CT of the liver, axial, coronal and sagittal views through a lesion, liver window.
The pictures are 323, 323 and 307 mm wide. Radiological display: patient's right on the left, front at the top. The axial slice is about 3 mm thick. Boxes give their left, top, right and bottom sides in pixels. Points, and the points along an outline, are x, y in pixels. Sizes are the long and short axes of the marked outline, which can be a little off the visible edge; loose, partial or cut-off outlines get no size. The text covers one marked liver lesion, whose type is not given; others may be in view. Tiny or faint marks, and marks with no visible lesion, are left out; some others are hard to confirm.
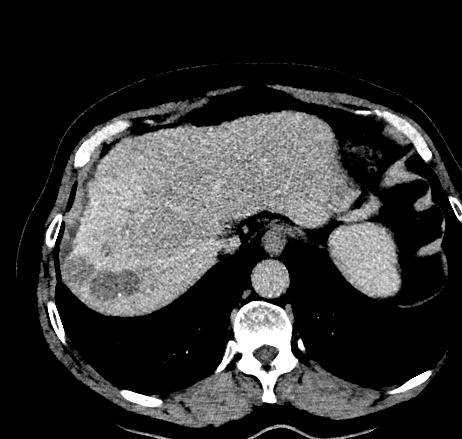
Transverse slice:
A hypoattenuating lesion is seen in the right lobe, posteriorly; it measures about 55 by 22 mm overall on this slice. Its attenuation is about 55 HU; the adjacent liver is about 85 HU. It may consist of adjoining lesions. Location on the image: left=64, top=256, right=140, bottom=300.
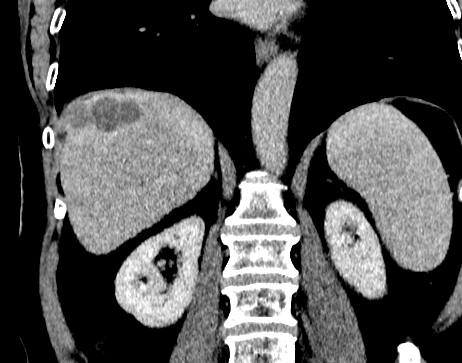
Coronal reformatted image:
52 by 25 mm. Location on the image: left=66, top=96, right=140, bottom=131.
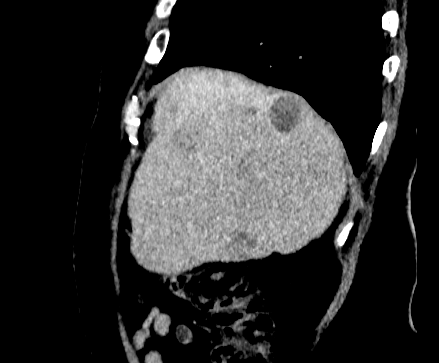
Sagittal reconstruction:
29 by 21 mm. It lies within left=271, top=93, right=301, bottom=132.
IMPRESSION: The lesion spans 55 mm transverse, 32 mm anteroposterior and 28 mm craniocaudal, volume about 17 mL.